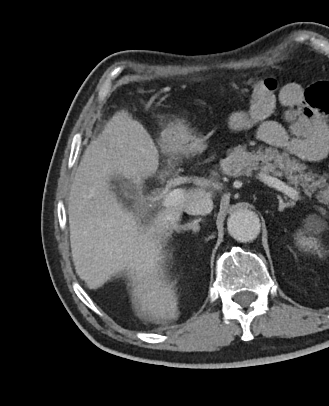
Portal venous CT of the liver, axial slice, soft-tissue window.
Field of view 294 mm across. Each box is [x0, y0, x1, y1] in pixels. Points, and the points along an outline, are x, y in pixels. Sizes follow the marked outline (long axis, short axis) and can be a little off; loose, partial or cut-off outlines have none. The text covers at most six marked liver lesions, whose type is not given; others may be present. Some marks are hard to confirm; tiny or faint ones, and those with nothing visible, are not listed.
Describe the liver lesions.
A hypoattenuating lesion is seen in the right lobe, toward the back. It is larger on the slices above.
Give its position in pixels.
Position: (138, 305).